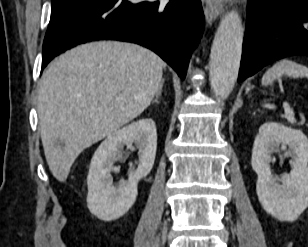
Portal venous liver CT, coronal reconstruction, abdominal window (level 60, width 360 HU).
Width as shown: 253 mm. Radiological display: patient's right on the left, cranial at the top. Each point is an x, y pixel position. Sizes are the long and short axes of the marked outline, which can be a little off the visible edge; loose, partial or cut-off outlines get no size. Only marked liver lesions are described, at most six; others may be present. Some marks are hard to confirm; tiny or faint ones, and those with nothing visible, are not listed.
- Findings: There is a hypoattenuating, poorly enhancing lesion in the right hepatic lobe.
- Appearance: It is hypoattenuating to the liver parenchyma by about 35 HU (55 versus 90 HU).
- Position: (58, 145).
- Impression: Hypoattenuating, poorly enhancing lesion in the right hepatic lobe on this plane.